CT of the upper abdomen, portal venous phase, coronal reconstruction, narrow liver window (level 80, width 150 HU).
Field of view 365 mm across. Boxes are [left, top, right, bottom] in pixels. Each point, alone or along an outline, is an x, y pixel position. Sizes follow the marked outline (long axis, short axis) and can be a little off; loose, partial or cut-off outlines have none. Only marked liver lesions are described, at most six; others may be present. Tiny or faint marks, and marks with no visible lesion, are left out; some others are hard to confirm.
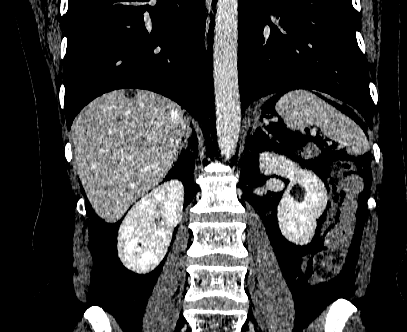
Findings: Hypoattenuating lesion in the right lobe, subcapsular, about 1.1 x 0.8 cm. It is hypoattenuating to the liver parenchyma by about 65 HU (25 versus 90 HU). It is well circumscribed. Position: [124, 90, 135, 98].
Impression: Hypoattenuating lesion in the right lobe, up to 1.1 cm here.